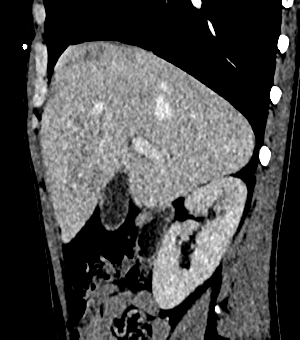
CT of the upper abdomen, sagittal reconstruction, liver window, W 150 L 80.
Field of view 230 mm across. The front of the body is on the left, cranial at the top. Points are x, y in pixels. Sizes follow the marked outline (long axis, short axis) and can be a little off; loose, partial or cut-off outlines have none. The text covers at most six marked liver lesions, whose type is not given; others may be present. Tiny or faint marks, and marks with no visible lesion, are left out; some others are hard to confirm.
Description: There is a hypoattenuating focal lesion in the liver. Its attenuation is about 75 HU; the adjacent liver is about 95 HU. Location on the image: (89, 55).
IMPRESSION: Hypoattenuating focal lesion in the liver on this plane.